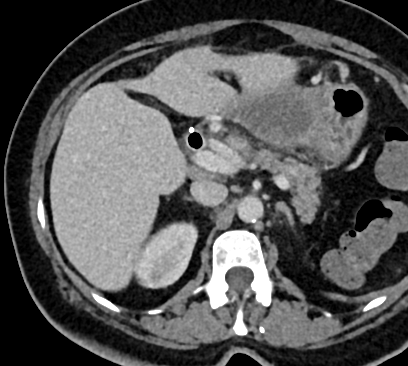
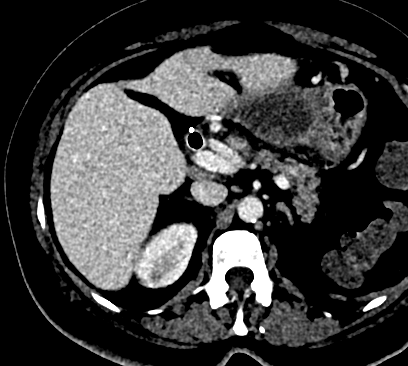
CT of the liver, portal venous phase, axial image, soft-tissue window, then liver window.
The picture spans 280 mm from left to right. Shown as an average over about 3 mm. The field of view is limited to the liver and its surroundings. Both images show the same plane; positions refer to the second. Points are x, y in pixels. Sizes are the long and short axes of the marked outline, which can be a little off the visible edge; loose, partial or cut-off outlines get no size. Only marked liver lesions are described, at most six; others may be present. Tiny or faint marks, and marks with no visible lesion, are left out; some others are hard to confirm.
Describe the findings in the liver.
Poorly enhancing, hypoattenuating lesion mostly in the left hepatic lobe. It is larger on the slices above.
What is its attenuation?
It is hypoattenuating to the liver parenchyma by about 80 HU (40 versus 120 HU).
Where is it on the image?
It lies at (285, 115).